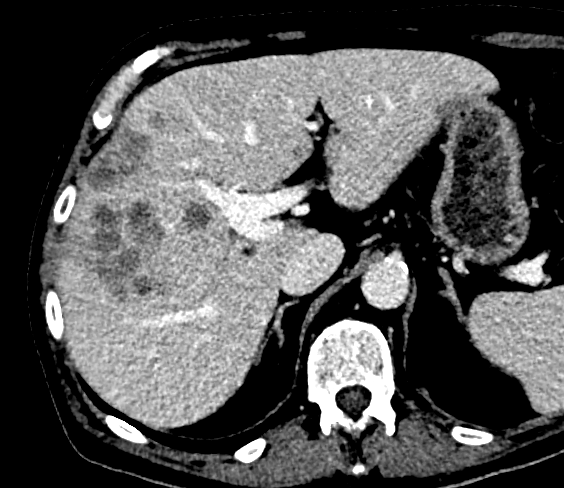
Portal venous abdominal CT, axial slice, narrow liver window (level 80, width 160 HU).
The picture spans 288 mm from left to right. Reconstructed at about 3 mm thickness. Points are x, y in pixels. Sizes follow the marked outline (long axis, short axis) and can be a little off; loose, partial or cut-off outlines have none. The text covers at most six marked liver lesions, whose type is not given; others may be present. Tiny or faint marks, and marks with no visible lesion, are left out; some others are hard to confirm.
- Findings: This slice shows six marked areas, which belong to four liver lesions. (1a) Hypoattenuating part, 5.4 x 4.4 cm overall, in the right liver lobe, at (117, 251). (1b) Hypoattenuating part, 3.9 x 2.2 cm, in the right hepatic lobe, anteriorly, at (127, 156). (1c) Rounded poorly enhancing, hypoattenuating part, 1.5 x 1.4 cm, in the right hepatic lobe, at (196, 216). (2) Hypoattenuating lesion in the left liver lobe, at (447, 109). (3) Hypoattenuating lesion in the right liver lobe, anteriorly, at (158, 120). It is larger on the slices below. (4) 0.6 cm hypoattenuating lesion in the right lobe, at (249, 250). At this size, lesion 4 is too small to characterize.
- Appearance: Part 1a is hypoattenuating to the liver parenchyma by about 30 HU (75 versus 105 HU). It enhances unevenly, from about 50 to 100 HU. Its outline is notched, as when neighboring lesions touch.
- Impression: Multiple liver lesions in both lobes, up to 5.4 cm here. All are hypoattenuating to the liver.